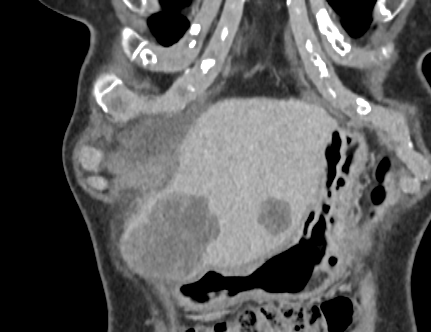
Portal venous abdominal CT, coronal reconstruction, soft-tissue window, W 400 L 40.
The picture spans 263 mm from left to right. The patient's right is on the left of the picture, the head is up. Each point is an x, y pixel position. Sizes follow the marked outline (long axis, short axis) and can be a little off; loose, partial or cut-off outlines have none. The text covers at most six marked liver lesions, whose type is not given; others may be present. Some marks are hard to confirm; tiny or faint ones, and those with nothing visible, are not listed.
On this image: This plane shows two marked liver lesions. (1) Hypoattenuating, poorly enhancing mass, 62 x 49 mm, in the liver, at (174, 239). (2) 24 x 21 mm rounded poorly enhancing, hypoattenuating lesion in the left hepatic lobe, at (275, 215). Lesion 1's attenuation is about 40 HU; the adjacent liver is about 105 HU.
Impression: Multiple liver lesions, up to 6.2 cm here.